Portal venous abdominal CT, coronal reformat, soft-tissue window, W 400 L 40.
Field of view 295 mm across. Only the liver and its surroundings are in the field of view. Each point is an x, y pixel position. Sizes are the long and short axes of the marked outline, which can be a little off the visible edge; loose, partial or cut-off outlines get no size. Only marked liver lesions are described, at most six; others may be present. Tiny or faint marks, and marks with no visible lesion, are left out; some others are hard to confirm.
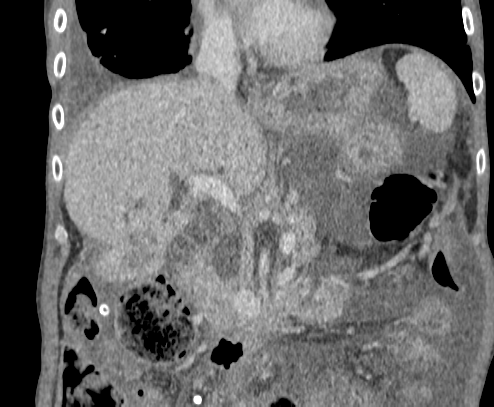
- Findings: A hypoattenuating lesion is seen in the right lobe.
- Appearance: It measures about 65 HU against about 95 HU in the liver around it.
- Position: It lies at (141, 246).
- Impression: Hypoattenuating lesion in the right lobe on this plane.